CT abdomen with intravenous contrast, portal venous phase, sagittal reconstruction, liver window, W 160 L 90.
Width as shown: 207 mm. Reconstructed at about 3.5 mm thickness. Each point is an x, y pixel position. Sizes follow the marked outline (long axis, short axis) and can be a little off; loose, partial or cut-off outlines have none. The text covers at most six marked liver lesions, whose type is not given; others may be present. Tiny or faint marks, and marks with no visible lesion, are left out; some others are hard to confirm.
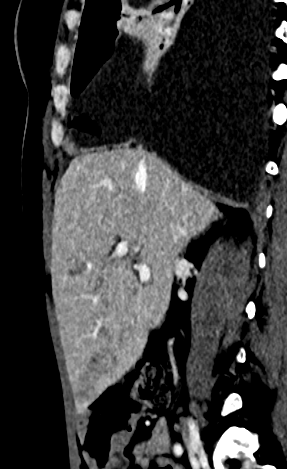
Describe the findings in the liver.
This plane shows at least two marked liver lesions. (1) Faintly hypoattenuating mass in the liver, 4.2 x 1.8 cm overall, at (102, 364). (2) Hypoattenuating lesion, 1.4 x 0.9 cm, in the liver, at (79, 266).
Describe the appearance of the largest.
Lesion 1 is hypoattenuating to the liver parenchyma by about 15 HU (85 versus 100 HU). Its outline is notched, as when neighboring lesions touch.